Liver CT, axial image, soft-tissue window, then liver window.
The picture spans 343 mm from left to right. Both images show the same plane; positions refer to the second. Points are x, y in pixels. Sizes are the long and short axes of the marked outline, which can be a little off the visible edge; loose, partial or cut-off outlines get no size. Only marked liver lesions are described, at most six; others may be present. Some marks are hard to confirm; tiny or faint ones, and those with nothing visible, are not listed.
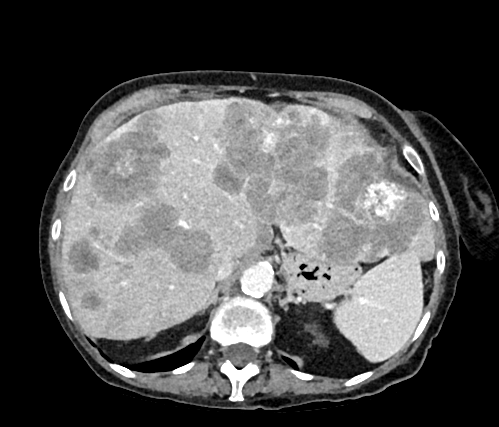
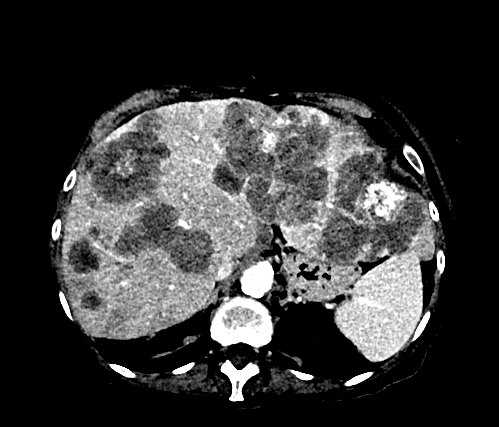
FINDINGS: This slice shows at least six marked areas, which belong to at least four liver lesions. (1a) Lobulated hypoattenuating part, 101 by 78 mm overall, mostly in the left hepatic lobe, at (274, 157). (1b) Hypoattenuating part in the liver, 116 by 69 mm overall, at (127, 169). (1c) Large heterogeneous part, in the left hepatic lobe, at (376, 217). (2) Round hypoattenuating focal lesion, 24 by 22 mm, in the right lobe, at (82, 257). (3) 14 by 12 mm rounded hypoattenuating lesion in the right lobe, toward the back, at (90, 300). (4) Hypoattenuating focal lesion, 7 mm, in the right hepatic lobe, at (94, 232). At this size, lesion 4 is too small to characterize. Part 1a is hypoattenuating to the liver parenchyma by about 45 HU (95 versus 140 HU). Its attenuation is heterogeneous, from about 70 to 145 HU. It may consist of adjoining lesions.
Impression: Multiple liver lesions in both lobes.